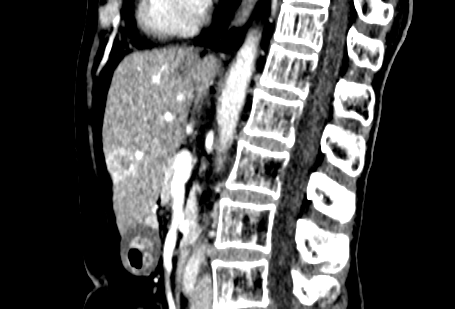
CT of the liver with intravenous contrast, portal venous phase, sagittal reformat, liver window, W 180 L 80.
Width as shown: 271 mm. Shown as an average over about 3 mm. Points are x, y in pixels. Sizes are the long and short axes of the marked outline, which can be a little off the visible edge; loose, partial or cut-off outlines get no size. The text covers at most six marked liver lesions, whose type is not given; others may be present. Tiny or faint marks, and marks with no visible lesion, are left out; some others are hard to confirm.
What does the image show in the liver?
There is a faintly hyperattenuating focal lesion in the left hepatic lobe, subcapsular.
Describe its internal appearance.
It is hyperattenuating to the liver parenchyma by about 10 HU (120 versus 110 HU).
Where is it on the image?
It lies at (117, 162).